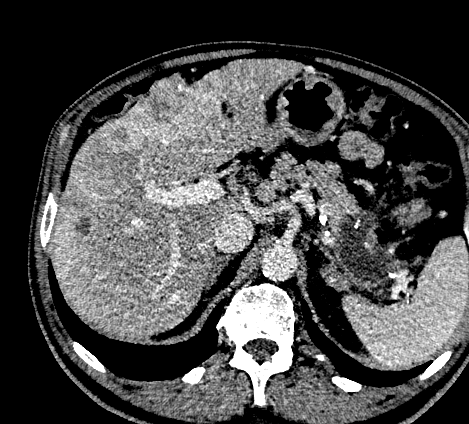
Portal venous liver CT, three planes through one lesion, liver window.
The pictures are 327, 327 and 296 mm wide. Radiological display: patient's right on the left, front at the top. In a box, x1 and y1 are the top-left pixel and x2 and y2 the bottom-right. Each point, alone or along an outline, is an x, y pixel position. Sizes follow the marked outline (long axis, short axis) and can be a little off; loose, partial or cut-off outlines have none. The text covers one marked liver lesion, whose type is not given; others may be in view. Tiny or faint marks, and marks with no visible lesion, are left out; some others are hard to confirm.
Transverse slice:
Rounded hypoattenuating lesion in the right hepatic lobe, about 13 by 11 mm. It is hypoattenuating to the liver parenchyma by about 50 HU (40 versus 90 HU). Outline: 82,217 88,218 90,222 89,230 86,234 77,231 75,227 77,221.
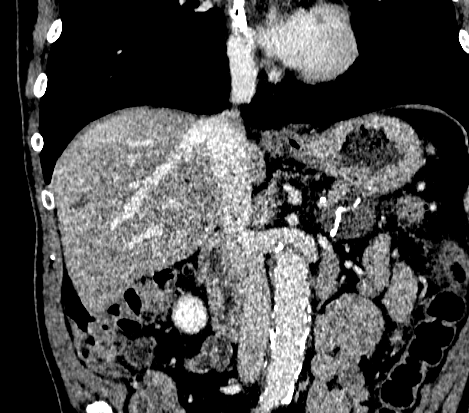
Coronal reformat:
14 by 8 mm. Its outline runs through 82,194 88,194 90,196 88,203 83,207 74,207 74,202.
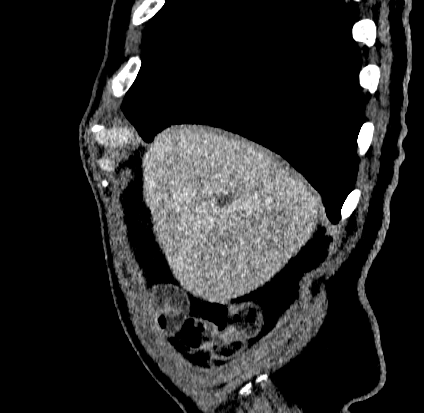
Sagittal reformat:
13 by 9 mm. Outline: 221,194 233,195 233,200 231,203 223,207 218,206 217,198.
Summary: The lesion spans 13 mm transverse, 13 mm anteroposterior and 11 mm craniocaudal, volume about 0.75 mL.